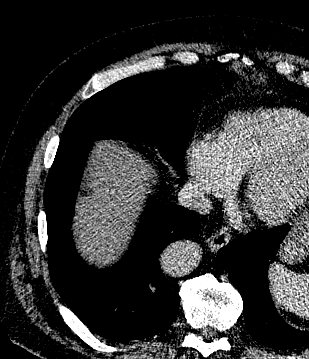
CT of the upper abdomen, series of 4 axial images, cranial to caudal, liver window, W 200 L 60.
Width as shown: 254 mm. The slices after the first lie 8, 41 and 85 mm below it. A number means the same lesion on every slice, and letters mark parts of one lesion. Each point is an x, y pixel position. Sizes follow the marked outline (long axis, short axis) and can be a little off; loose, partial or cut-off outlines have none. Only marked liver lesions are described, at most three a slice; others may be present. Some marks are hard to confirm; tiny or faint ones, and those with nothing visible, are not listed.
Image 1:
(1) There is a hypoattenuating lesion in the right hepatic lobe. This slice passes near its upper end. It measures about 5 HU against about 55 HU in the liver around it. It lies at (87, 192).
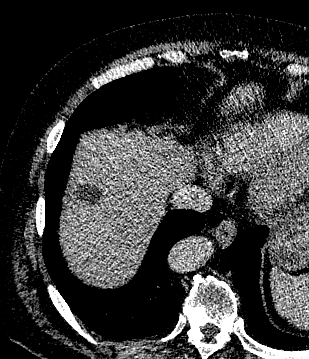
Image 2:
(1) There is an ovoid hypoattenuating focal lesion in the right hepatic lobe, measuring about 23 x 17 mm. It measures about 10 HU against about 65 HU in the liver around it.
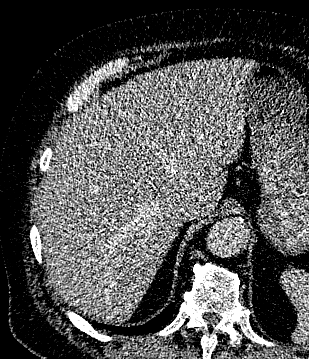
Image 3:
No focal liver lesion is marked on this slice.
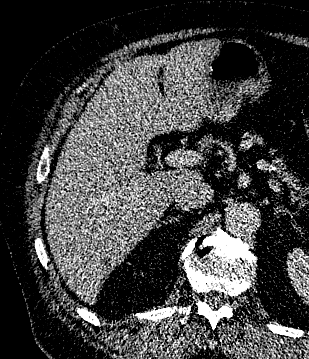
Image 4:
(2) A hypoattenuating lesion is seen in the right liver lobe, toward the back; it measures about 7 mm on this slice. At this size it is too small to characterize. It lies at (107, 262).
Impression: The scan holds two marked liver lesions in the right lobe. The largest has a longest axial diameter of 23 mm over all slices, spans 17 mm from top to bottom and holds about 3 mL.